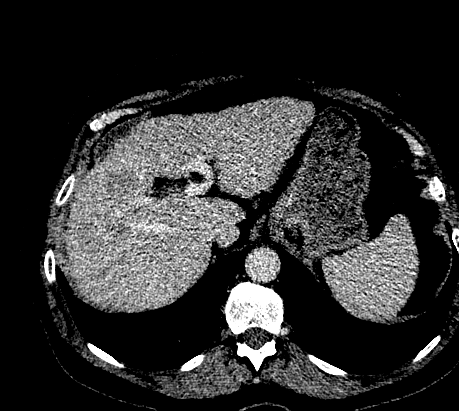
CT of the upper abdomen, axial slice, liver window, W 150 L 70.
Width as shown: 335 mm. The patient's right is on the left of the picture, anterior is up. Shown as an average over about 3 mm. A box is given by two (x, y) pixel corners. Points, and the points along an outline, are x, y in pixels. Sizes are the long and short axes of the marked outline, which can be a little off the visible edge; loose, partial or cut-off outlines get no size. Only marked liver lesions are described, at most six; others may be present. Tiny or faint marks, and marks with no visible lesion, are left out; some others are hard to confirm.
FINDINGS: Hypoattenuating focal lesion in the right hepatic lobe, about 2.1 x 1.7 cm. It measures about 65 HU against about 85 HU in the liver around it. Its bounding box is (107, 174)-(134, 195).
Conclusion: Hypoattenuating focal lesion in the right hepatic lobe, up to 2.1 cm here.